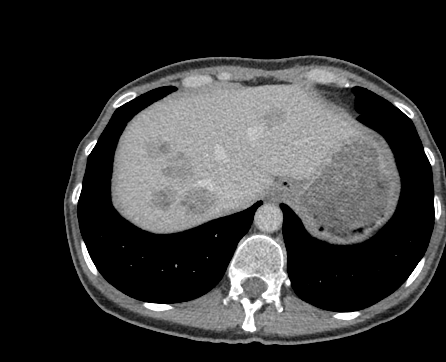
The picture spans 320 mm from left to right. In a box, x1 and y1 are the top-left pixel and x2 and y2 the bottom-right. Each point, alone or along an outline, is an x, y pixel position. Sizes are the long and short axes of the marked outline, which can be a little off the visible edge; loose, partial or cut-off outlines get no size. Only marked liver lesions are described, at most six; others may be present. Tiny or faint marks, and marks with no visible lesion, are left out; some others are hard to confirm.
CT of the liver with intravenous contrast, portal venous phase, axial slice, soft-tissue window.
There are four marked areas on this slice; they are parts of three liver lesions. (1) Hypoattenuating mass lesion, 41 x 21 mm overall, in the liver, outline 157,139 166,142 173,152 183,153 189,158 193,168 193,176 189,181 181,184 174,182 163,172 165,166 164,159 161,157 151,157 148,155 146,144 149,141. (2a) Ovoid hypoattenuating part, 26 x 20 mm, in the liver, outline 193,188 204,188 215,196 215,203 207,212 203,214 193,214 187,212 180,202 184,194. (2b) Oval poorly enhancing, hypoattenuating part, 21 x 15 mm, in the right hepatic lobe, outline 168,187 172,188 175,191 175,202 164,210 152,208 150,206 150,199 153,193. (3) Oval hypoattenuating lesion, 18 x 14 mm, in the left hepatic lobe, outline 271,107 276,107 283,110 284,119 282,122 276,125 267,127 262,122 261,117. Lesion 1's attenuation is about 75 HU; the adjacent liver is about 105 HU. It may consist of adjoining lesions.